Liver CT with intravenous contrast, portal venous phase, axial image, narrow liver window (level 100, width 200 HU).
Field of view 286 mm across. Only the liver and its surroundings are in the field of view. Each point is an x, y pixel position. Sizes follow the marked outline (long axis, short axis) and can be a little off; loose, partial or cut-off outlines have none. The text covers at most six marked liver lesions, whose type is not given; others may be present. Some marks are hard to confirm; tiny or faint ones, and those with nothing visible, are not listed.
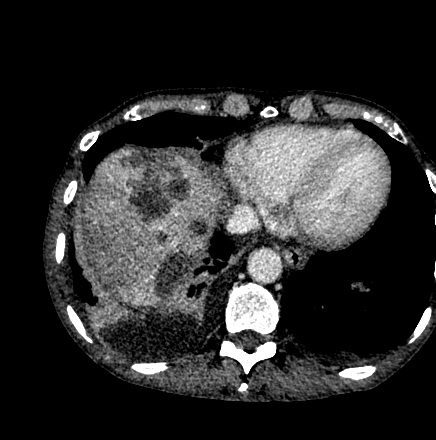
FINDINGS: There are at least four marked areas on this slice; they are parts of at least two liver lesions. (1a) Hypoattenuating part, in the liver, at (161, 183). This slice passes near its upper end. (1b) Hypoattenuating, poorly enhancing part mainly in the right lobe, at (188, 261). It is larger on the slices below. (2) 12 by 11 mm round poorly enhancing, hypoattenuating focal lesion in the liver, at (199, 227). (1c) Hypoattenuating part in the right hepatic lobe, at (161, 237). This slice passes near its upper end. Part 1a's attenuation is about 60 HU; the adjacent liver is about 110 HU. It enhances only in part, measuring from about 30 to 100 HU.
Conclusion: Multiple liver lesions. All are hypoattenuating to the liver.